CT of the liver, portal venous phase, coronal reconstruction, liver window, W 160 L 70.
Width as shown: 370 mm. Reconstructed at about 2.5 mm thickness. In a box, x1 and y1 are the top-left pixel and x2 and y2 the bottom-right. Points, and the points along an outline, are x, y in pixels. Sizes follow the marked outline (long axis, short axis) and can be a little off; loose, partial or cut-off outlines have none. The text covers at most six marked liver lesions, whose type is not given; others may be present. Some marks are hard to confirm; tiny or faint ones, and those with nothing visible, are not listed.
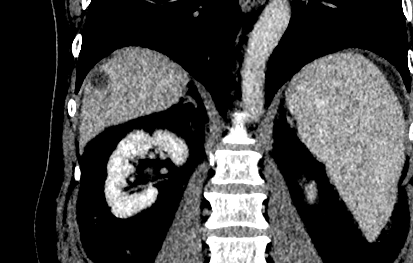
Description: There is a rounded hypoattenuating, poorly enhancing lesion in the liver, subcapsular, measuring about 2.0 x 1.8 cm. Its attenuation is about 35 HU; the adjacent liver is about 75 HU. Location on the image: x1=89 y1=70 x2=110 y2=89.
Conclusion: Rounded hypoattenuating, poorly enhancing lesion in the liver, up to 2.0 cm here.